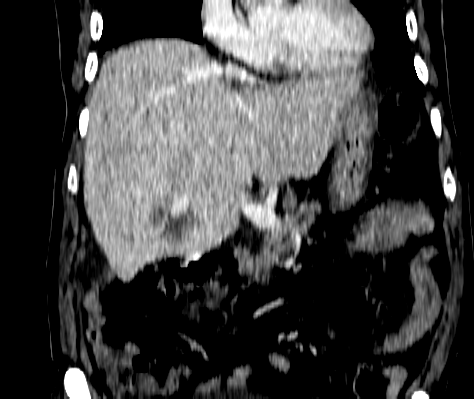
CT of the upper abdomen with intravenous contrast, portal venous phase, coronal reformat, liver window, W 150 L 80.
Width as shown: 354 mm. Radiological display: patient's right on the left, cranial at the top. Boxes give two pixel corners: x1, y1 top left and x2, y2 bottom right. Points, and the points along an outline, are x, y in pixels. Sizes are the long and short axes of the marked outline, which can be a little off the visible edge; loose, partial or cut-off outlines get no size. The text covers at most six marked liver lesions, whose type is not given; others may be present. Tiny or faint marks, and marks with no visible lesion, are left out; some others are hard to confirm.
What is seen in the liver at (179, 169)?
Slightly hypoattenuating lesion in the liver. It is hypoattenuating to the liver parenchyma by about 10 HU (95 versus 105 HU).
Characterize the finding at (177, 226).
Lobulated hypoattenuating mass in the liver. It measures about 70 HU against about 105 HU in the liver around it. Its outline is notched, as when neighboring lesions touch.